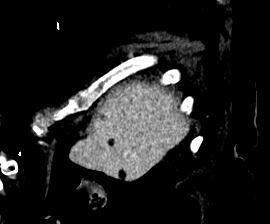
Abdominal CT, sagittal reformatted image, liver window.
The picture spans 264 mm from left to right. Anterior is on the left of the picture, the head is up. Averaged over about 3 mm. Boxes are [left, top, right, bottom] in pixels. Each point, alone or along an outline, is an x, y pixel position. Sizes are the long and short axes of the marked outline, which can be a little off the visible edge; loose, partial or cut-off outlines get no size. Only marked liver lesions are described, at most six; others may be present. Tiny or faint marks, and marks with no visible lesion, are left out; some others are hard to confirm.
Two focal liver lesions are marked on this plane. (1) 10 by 7 mm oval hypoattenuating focal lesion in the right hepatic lobe, subcapsular, within [119, 169, 125, 178]. (2) Hypoattenuating focal lesion, 8 by 6 mm, in the right hepatic lobe, within [108, 138, 113, 145]. At this size, lesion 2 is too small to characterize. Lesion 1 is well defined.